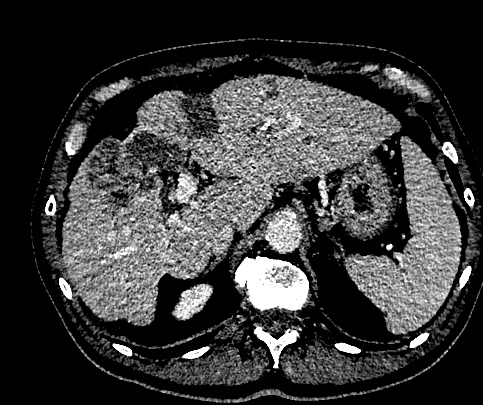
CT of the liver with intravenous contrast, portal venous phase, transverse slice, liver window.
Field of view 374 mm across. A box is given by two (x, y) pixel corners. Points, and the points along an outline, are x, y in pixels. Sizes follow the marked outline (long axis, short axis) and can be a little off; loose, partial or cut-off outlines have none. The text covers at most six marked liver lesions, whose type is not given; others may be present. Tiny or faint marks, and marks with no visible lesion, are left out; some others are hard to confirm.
There are three marked areas on this slice; they are parts of two liver lesions. (1a) Lobulated hypoattenuating part in the right hepatic lobe, abutting the liver capsule, 7.8 x 5.7 cm overall, within (84, 133)-(183, 211). (1b) Oval poorly enhancing, hypoattenuating part, 3.6 x 2.6 cm, in the liver, within (185, 93)-(217, 137). (2) Poorly enhancing, hypoattenuating focal lesion in the left liver lobe, at (272, 93). This slice passes near its lower end. Part 1a measures about 55 HU against about 95 HU in the liver around it. It enhances only in part, measuring from about 20 to 90 HU. It could be a cluster of lesions or two adjacent lesions that have merged.